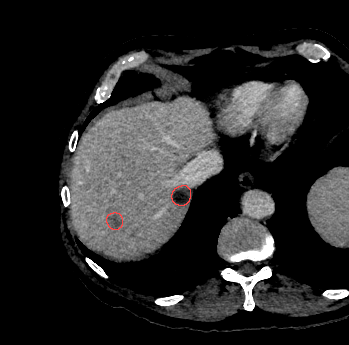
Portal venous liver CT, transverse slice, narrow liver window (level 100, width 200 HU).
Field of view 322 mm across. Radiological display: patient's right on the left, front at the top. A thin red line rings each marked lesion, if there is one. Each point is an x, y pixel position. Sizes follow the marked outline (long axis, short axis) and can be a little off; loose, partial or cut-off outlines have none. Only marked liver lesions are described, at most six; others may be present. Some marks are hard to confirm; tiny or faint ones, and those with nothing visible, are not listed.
Description: Two focal liver lesions are marked on this slice. (1) 1.8 x 1.6 cm round hypoattenuating lesion in the right liver lobe, at (181, 195). (2) Round hypoattenuating lesion, 1.5 x 1.4 cm, in the right hepatic lobe, toward the back, at (114, 220). Lesion 1 is hypoattenuating to the liver parenchyma by about 85 HU (20 versus 105 HU).
IMPRESSION: Two liver lesions in the right lobe, the largest 1.8 cm on this slice.